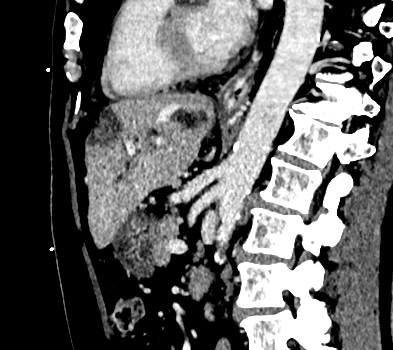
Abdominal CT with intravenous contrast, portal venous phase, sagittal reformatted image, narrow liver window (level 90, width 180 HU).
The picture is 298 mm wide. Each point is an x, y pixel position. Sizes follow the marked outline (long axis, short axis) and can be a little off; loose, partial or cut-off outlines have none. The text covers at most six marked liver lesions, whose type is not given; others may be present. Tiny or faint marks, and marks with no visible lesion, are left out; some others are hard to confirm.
Findings: Two marked liver lesions are seen on this plane. (1) 3.2 x 2.3 cm poorly enhancing, hypoattenuating lesion in the left hepatic lobe, abutting the liver capsule, at (106, 129). (2) 2.7 x 1.4 cm hypoattenuating, poorly enhancing lesion in the left liver lobe, at (188, 119). Lesion 1 is hypoattenuating to the liver parenchyma by about 55 HU (50 versus 105 HU).
Summary: Two liver lesions in the left lobe, the largest 3.2 cm on this plane.